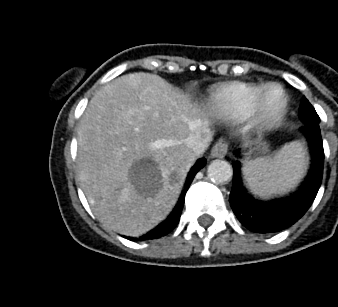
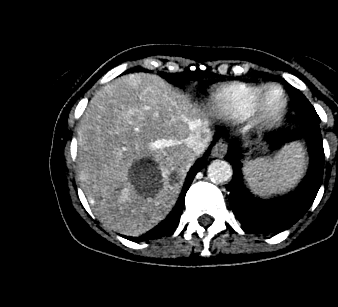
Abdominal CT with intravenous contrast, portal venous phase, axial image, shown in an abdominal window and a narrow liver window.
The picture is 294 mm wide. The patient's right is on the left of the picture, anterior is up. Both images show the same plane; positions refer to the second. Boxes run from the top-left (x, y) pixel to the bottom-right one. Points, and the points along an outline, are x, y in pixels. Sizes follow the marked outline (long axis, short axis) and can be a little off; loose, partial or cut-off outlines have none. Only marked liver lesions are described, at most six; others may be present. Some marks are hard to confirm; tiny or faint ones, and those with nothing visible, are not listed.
Description: There is a lobulated hypoattenuating, poorly enhancing lesion mainly in the right lobe, measuring about 48 by 36 mm overall. It is hypoattenuating to the liver parenchyma by about 50 HU (40 versus 90 HU). It could be a cluster of lesions or two adjacent lesions that have merged. Position: (128, 157) to (182, 198).
IMPRESSION: Lobulated hypoattenuating, poorly enhancing lesion, 4.8 cm, mainly in the right lobe.